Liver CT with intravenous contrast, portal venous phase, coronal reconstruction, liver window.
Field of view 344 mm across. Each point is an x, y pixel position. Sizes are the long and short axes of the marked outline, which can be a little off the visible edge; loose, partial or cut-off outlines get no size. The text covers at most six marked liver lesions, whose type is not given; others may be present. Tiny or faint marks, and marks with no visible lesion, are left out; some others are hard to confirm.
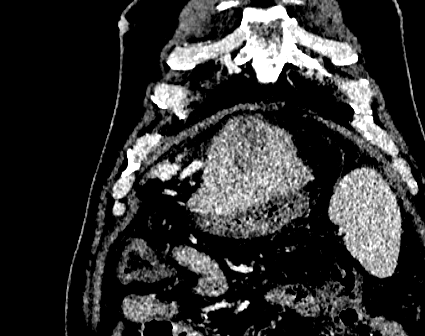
FINDINGS: Mass with heterogeneous contrast enhancement in the left liver lobe. It ranges from about 50 to 115 HU. It lies at (246, 142).
Conclusion: Mass with heterogeneous contrast enhancement in the left liver lobe.